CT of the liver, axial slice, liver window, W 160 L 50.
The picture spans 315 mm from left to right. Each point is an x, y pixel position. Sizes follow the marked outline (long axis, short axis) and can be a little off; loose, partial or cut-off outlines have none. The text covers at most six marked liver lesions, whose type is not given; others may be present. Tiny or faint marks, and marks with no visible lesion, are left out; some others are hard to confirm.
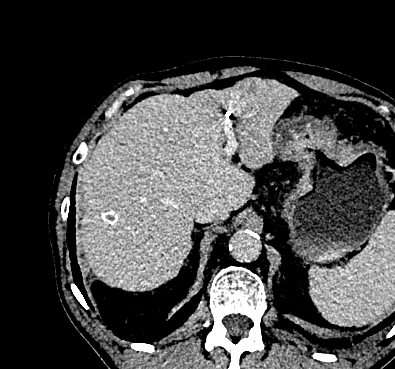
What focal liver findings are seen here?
A hypoattenuating lesion is seen in the right lobe; it measures about 9 mm on this slice. It is too small to characterize.
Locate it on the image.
Location on the image: (110, 217).